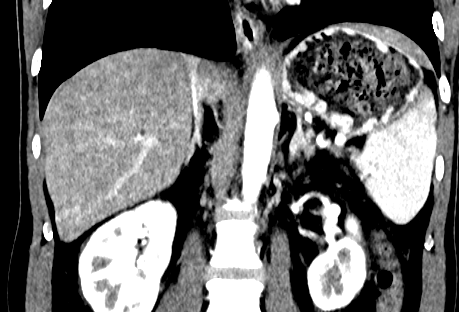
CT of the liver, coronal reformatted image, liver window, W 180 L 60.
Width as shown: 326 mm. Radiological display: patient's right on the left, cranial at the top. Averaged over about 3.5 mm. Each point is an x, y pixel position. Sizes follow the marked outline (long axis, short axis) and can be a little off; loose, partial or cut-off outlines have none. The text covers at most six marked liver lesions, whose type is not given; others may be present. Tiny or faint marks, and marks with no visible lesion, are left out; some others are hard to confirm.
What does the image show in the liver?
This plane shows a hyperattenuating lesion in the right hepatic lobe.
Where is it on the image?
It lies at (68, 210).